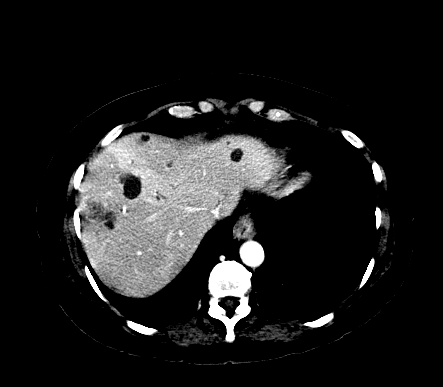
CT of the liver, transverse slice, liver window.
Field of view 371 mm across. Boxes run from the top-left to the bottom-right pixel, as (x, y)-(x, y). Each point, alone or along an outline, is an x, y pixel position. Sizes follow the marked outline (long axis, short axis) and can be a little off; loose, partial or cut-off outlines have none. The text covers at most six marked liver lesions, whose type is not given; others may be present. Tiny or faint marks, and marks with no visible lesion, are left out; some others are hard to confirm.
On this image: At least four marked liver lesions are seen on this slice. (1) Hypoattenuating lesion, 28 x 14 mm, in the right hepatic lobe, outline (91, 203) (99, 204) (112, 213) (114, 216) (114, 223) (112, 228) (106, 227) (89, 216) (89, 205). (2) 21 x 16 mm hypoattenuating focal lesion in the right lobe, outline (127, 174) (138, 178) (140, 182) (140, 191) (133, 198) (129, 198) (125, 196) (122, 190) (120, 179). (3) 11 x 10 mm rounded hypoattenuating lesion in the left lobe, outline (236, 149) (239, 149) (242, 153) (240, 159) (237, 161) (231, 158) (231, 153). (4) 9 x 7 mm hypoattenuating lesion in the liver, outline (143, 134) (148, 135) (149, 138) (146, 141) (141, 142) (140, 138). Lesion 1 is hypoattenuating to the liver parenchyma by about 50 HU (50 versus 100 HU).
Summary: Multiple liver lesions in both lobes, up to 2.8 cm here. All are hypoattenuating to the liver.